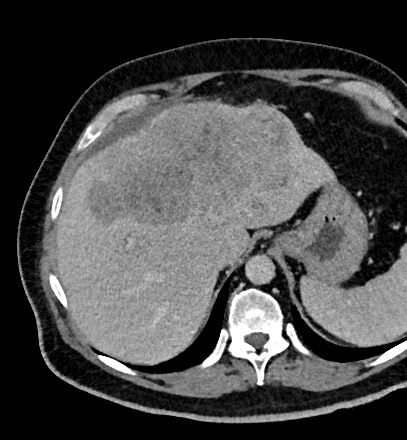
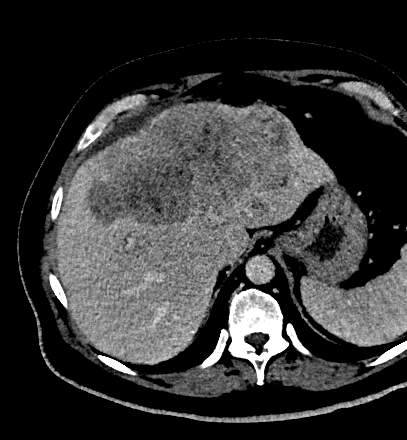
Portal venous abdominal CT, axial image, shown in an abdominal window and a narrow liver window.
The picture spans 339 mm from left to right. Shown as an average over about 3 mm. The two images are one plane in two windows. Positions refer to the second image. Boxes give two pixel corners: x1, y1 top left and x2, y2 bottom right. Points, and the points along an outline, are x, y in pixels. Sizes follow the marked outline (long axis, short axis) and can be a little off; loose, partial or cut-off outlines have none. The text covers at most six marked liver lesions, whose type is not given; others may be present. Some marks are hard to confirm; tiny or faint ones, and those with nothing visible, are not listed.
On this image: There is a hypoattenuating mass lesion in the liver, measuring about 181 x 87 mm. Its attenuation is about 70 HU; the adjacent liver is about 95 HU. Position: x1=87 y1=105 x2=293 y2=226.
Impression: Hypoattenuating mass lesion in the liver, 18.1 cm on this slice.